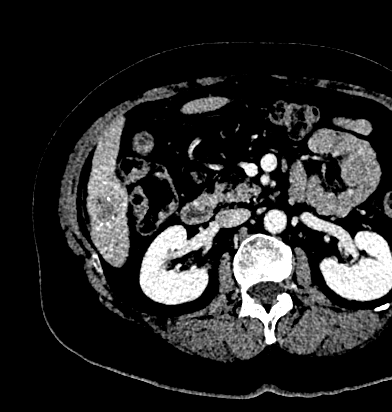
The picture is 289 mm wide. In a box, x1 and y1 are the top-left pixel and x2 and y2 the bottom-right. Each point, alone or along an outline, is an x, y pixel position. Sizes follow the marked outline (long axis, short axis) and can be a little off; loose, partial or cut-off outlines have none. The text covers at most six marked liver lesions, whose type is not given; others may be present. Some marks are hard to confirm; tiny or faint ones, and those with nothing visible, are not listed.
Liver CT with intravenous contrast, portal venous phase, axial image, liver window, W 180 L 70.
There is a hypoattenuating, poorly enhancing lesion in the right lobe. This slice passes near its upper end. It is hypoattenuating to the liver parenchyma by about 40 HU (60 versus 100 HU). Location on the image: (107, 209).